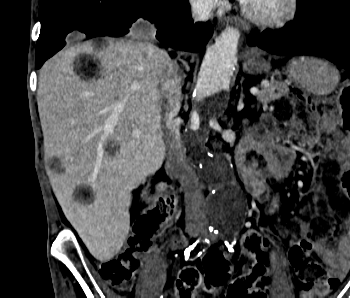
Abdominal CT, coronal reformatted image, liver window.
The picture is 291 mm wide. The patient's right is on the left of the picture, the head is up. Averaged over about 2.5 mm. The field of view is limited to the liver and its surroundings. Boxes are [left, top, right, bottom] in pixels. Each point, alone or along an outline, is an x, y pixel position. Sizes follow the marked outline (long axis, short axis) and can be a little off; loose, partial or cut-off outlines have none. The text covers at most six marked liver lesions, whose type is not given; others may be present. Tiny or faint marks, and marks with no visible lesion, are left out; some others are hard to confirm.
On this image: At least five marked liver lesions are seen on this plane. (1) Hypoattenuating lesion, 27 by 25 mm, in the right hepatic lobe, within [73, 53, 102, 81]. (2) Hypoattenuating lesion, 20 by 18 mm, in the right hepatic lobe, within [72, 184, 95, 205]. (3) Ovoid hypoattenuating lesion, in the right lobe, at (54, 164). This plane passes near its edge. (4) Hypoattenuating lesion, 14 by 13 mm, in the right liver lobe, within [104, 140, 119, 156]. (5) Hypoattenuating focal lesion, 13 by 12 mm, in the right liver lobe, subcapsular, within [93, 37, 108, 50]. Lesion 1's attenuation is about 45 HU; the adjacent liver is about 95 HU.
Impression: Multiple liver lesions in the right lobe, up to 2.7 cm here. All are hypoattenuating to the liver.